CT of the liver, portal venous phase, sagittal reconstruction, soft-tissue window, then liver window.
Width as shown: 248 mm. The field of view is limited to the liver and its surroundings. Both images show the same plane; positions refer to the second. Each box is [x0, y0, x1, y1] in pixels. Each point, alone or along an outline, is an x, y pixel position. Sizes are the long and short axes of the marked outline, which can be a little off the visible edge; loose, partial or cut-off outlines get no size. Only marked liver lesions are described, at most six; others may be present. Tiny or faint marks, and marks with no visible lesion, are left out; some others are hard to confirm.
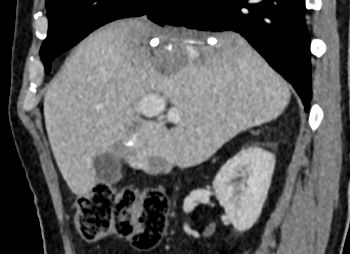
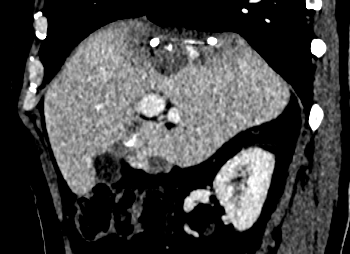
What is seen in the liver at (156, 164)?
Round hypoattenuating, poorly enhancing lesion in the liver, subcapsular. Only its margin lies in this plane. It is hypoattenuating to the liver parenchyma by about 50 HU (60 versus 110 HU).
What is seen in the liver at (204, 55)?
Hypoattenuating lesion in the right liver lobe. It measures about 75 HU against about 100 HU in the liver around it. It could be a cluster of lesions or two adjacent lesions that have merged.
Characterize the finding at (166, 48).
Large hypoattenuating lesion in the liver, subcapsular. It is hypoattenuating to the liver parenchyma by about 40 HU (65 versus 105 HU). Its attenuation is heterogeneous, from about 30 to 115 HU. It could be a cluster of lesions or two adjacent lesions that have merged. A markedly hyperattenuating focus of over 1000 HU lies within it at (154, 42).